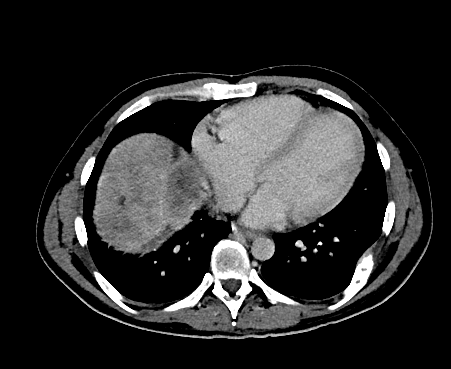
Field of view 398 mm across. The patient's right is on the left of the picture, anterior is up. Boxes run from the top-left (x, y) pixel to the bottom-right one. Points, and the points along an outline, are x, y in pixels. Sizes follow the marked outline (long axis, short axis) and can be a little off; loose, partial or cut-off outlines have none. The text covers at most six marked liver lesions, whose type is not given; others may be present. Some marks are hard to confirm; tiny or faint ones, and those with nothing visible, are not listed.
Abdominal CT, transverse slice, liver window.
On this image: One marked liver lesion appears as two separate parts on this slice. (1a) Large almost isoattenuating part, mainly in the right lobe, at (131, 203). (1b) Ovoid hypoattenuating part, 47 by 36 mm, in the liver, within (165, 161) to (205, 212).